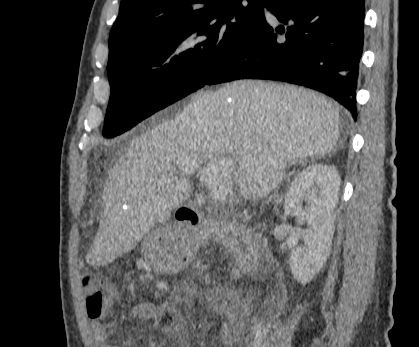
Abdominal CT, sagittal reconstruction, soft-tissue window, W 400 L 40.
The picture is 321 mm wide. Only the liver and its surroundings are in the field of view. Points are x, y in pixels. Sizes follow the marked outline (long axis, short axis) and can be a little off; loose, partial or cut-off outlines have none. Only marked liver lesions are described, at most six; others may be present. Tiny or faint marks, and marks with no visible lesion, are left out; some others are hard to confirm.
FINDINGS: No marked lesion here.